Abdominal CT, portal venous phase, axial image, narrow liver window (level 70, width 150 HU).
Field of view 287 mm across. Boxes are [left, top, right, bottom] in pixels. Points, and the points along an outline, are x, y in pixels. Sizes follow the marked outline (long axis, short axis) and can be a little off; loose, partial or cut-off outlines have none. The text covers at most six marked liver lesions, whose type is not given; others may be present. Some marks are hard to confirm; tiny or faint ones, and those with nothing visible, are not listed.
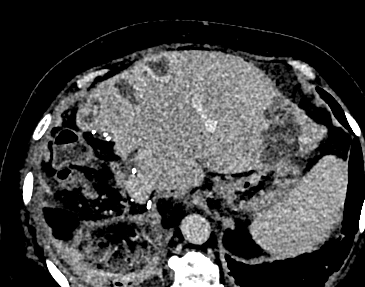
Four marked liver lesions are seen on this slice. (1) 5.7 x 3.9 cm hypoattenuating, poorly enhancing mass lesion in the liver, within [260, 97, 310, 166]. (2) Oval hypoattenuating, poorly enhancing focal lesion, in the liver, at (125, 89). It is larger on the slices below. (3) Hypoattenuating, poorly enhancing focal lesion, 1.7 x 1.5 cm, in the liver, within [148, 57, 168, 75]. (4) Hypoattenuating lesion, in the liver, at (94, 110). Lesion 1 measures about 45 HU against about 80 HU in the liver around it.